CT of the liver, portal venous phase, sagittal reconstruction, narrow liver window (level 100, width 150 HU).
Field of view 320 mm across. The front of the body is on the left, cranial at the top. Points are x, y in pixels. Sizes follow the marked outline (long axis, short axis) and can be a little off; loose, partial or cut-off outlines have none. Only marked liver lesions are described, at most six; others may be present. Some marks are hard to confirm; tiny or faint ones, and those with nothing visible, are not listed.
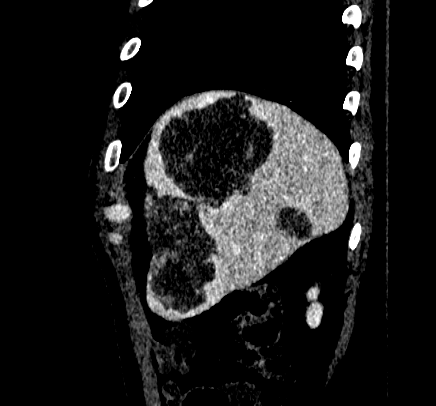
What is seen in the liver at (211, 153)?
Large lobulated hypoattenuating mass in the right liver lobe. It measures about 35 HU against about 120 HU in the liver around it. It enhances only in part. It could be a cluster of lesions or two adjacent lesions that have merged. It is well circumscribed.
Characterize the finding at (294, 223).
Poorly enhancing, hypoattenuating focal lesion in the right hepatic lobe, toward the back, about 29 x 19 mm. It is hypoattenuating to the liver parenchyma by about 70 HU (45 versus 115 HU). Its margin is well defined.